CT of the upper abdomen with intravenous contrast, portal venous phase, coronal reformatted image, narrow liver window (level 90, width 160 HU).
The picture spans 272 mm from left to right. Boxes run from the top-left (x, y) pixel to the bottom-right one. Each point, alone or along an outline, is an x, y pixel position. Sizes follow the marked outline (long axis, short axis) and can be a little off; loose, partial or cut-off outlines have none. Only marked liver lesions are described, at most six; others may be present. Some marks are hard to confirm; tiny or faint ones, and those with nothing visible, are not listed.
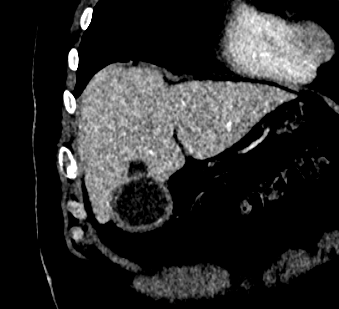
Description: This plane shows a hypoattenuating lesion in the liver. Position: (137, 171).
Conclusion: Hypoattenuating lesion in the liver.